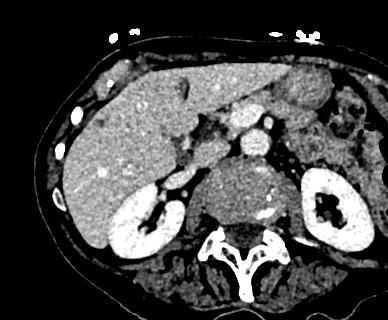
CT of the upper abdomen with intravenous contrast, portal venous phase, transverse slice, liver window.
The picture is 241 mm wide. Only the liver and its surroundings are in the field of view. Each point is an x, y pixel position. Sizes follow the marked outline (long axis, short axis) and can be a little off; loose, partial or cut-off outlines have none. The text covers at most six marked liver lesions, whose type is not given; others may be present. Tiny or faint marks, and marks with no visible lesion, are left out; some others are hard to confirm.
This slice shows a hypoattenuating lesion in the right lobe, about 0.8 x 0.6 cm. It is too small to characterize. Position: (101, 122).